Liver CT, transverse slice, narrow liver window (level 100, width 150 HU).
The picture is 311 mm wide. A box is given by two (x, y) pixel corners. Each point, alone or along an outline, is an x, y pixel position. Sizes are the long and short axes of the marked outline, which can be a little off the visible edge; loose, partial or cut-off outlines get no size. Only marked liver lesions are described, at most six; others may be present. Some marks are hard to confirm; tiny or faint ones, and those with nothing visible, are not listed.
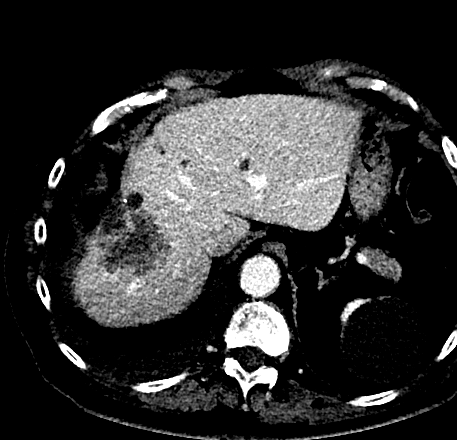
- Findings: This slice shows three marked liver lesions. (1) Hypoattenuating lesion, mostly in the right hepatic lobe, at (132, 245). (2) 8 x 6 mm hypoattenuating lesion in the left liver lobe, outline (245, 159) (248, 160) (248, 168) (246, 170) (242, 170) (240, 168) (240, 163). (3) Hypoattenuating lesion in the liver, at (184, 162). It is larger on the slices above. At this size, lesion 2 is too small to characterize.
- Appearance: Lesion 1 is hypoattenuating to the liver parenchyma by about 50 HU (70 versus 120 HU). Its attenuation is heterogeneous, from about 35 to 105 HU.
- Impression: Three liver lesions in both lobes on this slice. All are hypoattenuating to the liver.